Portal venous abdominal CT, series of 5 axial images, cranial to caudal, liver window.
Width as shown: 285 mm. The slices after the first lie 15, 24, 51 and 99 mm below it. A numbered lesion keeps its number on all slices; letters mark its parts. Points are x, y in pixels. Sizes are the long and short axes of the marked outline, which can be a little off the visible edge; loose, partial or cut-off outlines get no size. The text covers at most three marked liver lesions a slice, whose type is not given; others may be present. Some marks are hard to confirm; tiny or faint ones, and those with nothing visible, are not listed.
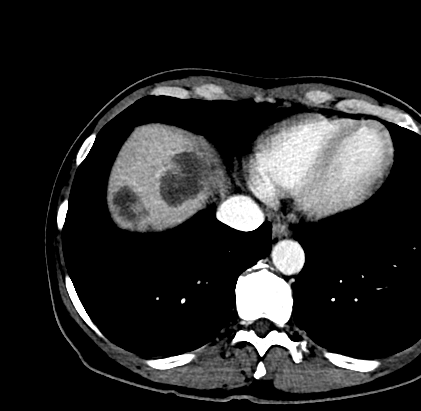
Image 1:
This slice shows two marked liver lesions. (1) 4.1 x 2.9 cm oval poorly enhancing, hypoattenuating mass lesion in the liver, at (184, 179). (2) 2.4 x 1.8 cm poorly enhancing, hypoattenuating lesion in the right liver lobe, at (126, 202). Lesion 1 is hypoattenuating to the liver parenchyma by about 65 HU (45 versus 110 HU).
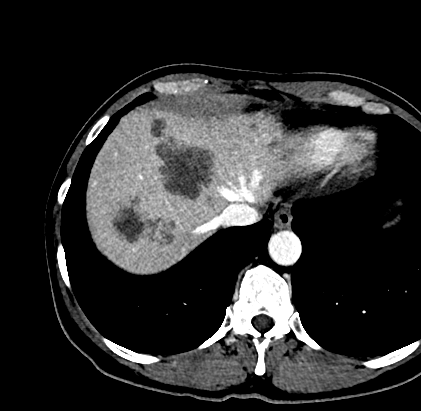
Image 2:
Four marked liver lesions are seen on this slice. (1) 4.5 x 3.9 cm poorly enhancing, hypoattenuating lesion in the liver, at (187, 170). (2) Poorly enhancing, hypoattenuating mass in the right liver lobe, at (128, 222). (3) 1.2 x 1.0 cm poorly enhancing, hypoattenuating lesion in the liver, at (158, 127). Lesion 1 measures about 55 HU against about 115 HU in the liver around it.
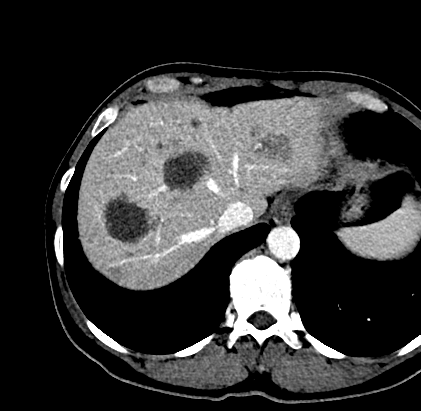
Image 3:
This slice shows five marked areas, which belong to four liver lesions. (2) 3.4 x 2.7 cm hypoattenuating mass lesion in the right hepatic lobe, at (125, 221). (1a) Poorly enhancing, hypoattenuating part, 3.3 x 2.8 cm, in the liver, at (183, 170). (4) Hypoattenuating lesion, 2.6 x 1.7 cm, in the left hepatic lobe, at (271, 146). Lesion 2 is hypoattenuating to the liver parenchyma by about 75 HU (35 versus 110 HU). It is well defined.
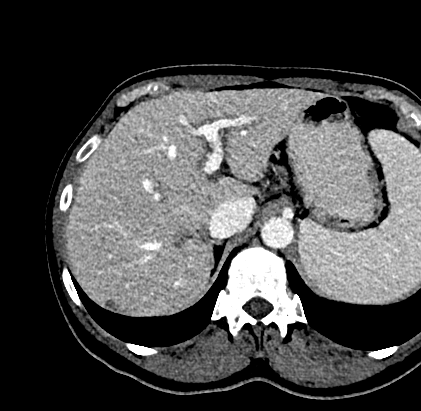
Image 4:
(5) This slice shows a hypoattenuating focal lesion in the right lobe, posteriorly, subcapsular, about 0.8 x 0.6 cm. Position: (111, 305).
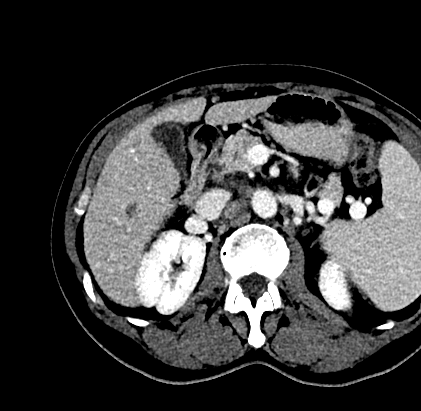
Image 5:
(6) There is a hypoattenuating lesion in the right liver lobe, measuring about 0.9 x 0.7 cm. Position: (131, 209).
Summary: Seven marked liver lesions are seen on these slices in both lobes. The largest is 4.0 x 4.5 x 4.5 cm in extent (transverse x anteroposterior x craniocaudal), about 34 mL.